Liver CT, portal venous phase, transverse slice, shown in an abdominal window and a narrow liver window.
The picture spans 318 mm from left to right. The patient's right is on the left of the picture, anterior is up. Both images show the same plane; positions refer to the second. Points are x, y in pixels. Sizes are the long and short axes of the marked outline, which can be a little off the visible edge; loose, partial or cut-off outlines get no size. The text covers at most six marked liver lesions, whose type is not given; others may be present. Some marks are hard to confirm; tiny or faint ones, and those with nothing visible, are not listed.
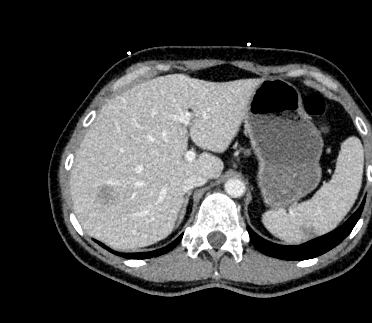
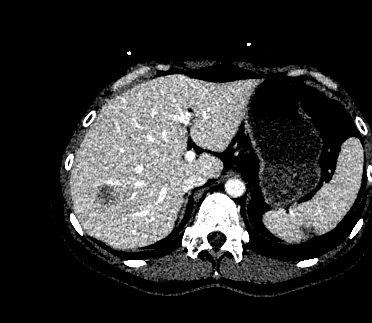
Description: There is a rounded hypoattenuating focal lesion in the right hepatic lobe, measuring about 19 x 18 mm. It measures about 90 HU against about 135 HU in the liver around it.
Conclusion: Rounded hypoattenuating focal lesion in the right hepatic lobe, 1.9 cm on this slice.